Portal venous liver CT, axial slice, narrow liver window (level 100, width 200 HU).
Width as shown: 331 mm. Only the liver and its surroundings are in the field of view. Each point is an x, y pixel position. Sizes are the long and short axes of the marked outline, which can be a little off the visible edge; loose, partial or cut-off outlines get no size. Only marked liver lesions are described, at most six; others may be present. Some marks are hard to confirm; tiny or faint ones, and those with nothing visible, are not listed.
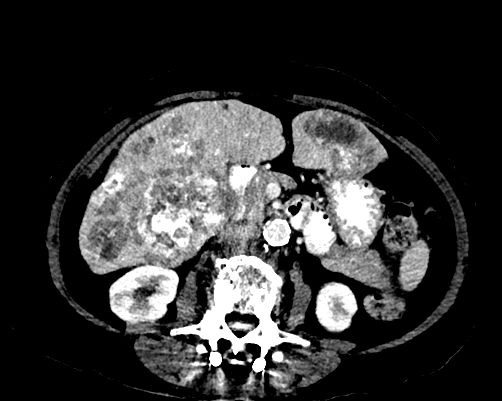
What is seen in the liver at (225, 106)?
Hypoattenuating lesion in the left hepatic lobe, about 4 mm. It is too small to characterize.
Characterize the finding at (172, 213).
Lobulated mass lesion with heterogeneous contrast enhancement mostly in the right hepatic lobe, about 108 x 83 mm overall. It could be a cluster of lesions or two adjacent lesions that have merged.
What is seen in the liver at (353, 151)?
Hypoattenuating mass in the left hepatic lobe, about 54 x 32 mm. Its attenuation is about 90 HU; the adjacent liver is about 130 HU. It enhances unevenly, from about 40 to 155 HU.